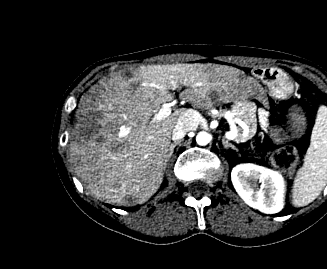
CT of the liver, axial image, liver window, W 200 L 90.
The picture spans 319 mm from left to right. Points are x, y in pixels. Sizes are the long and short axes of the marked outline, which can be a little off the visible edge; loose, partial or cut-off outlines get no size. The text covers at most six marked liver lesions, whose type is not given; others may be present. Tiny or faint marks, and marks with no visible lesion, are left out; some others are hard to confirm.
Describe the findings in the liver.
This slice shows at least six marked areas, which belong to at least three liver lesions. (1a) Large hypoattenuating part in the right lobe, at (92, 130). (2) Rounded hypoattenuating lesion, in the liver, at (213, 96). It is larger on the slices above. (1b) Rounded hypoattenuating part, 1.3 x 1.1 cm, in the liver, at (127, 74). (3) Oval hypoattenuating lesion, 1.4 x 1.0 cm, in the right lobe, posteriorly, subcapsular, at (129, 199). (1c) 1.1 x 0.8 cm ovoid hypoattenuating part in the liver, at (134, 86). (1d) 0.6 cm hypoattenuating part in the right hepatic lobe, toward the back, at (115, 185).
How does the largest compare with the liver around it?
Part 1a is hypoattenuating to the liver parenchyma by about 30 HU (75 versus 105 HU). It could be a cluster of lesions or two adjacent lesions that have merged.